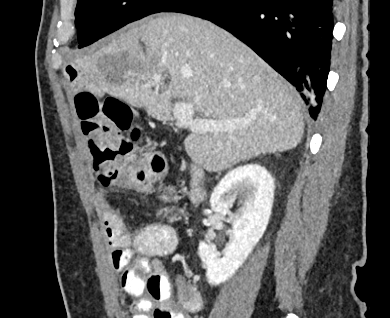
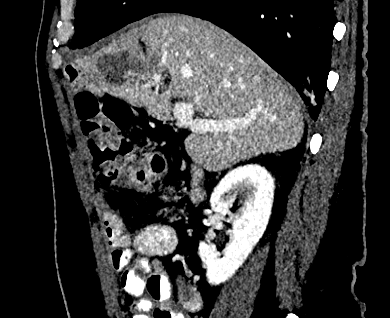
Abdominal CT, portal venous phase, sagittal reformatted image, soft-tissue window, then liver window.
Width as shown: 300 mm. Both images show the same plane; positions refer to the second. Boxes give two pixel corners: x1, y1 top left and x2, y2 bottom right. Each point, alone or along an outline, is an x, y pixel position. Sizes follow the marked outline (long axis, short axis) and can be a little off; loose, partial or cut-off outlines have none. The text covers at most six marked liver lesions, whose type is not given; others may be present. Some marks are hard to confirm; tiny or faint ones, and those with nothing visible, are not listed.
Findings: This plane shows a hypoattenuating lesion in the liver. It measures about 70 HU against about 110 HU in the liver around it. It enhances unevenly, from about 40 to 105 HU. It may consist of adjoining lesions. Position: (122, 67).
Summary: Hypoattenuating lesion in the liver on this plane.